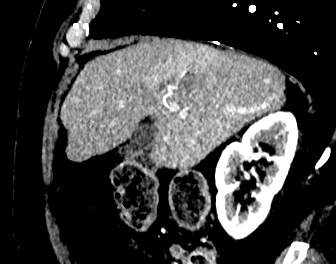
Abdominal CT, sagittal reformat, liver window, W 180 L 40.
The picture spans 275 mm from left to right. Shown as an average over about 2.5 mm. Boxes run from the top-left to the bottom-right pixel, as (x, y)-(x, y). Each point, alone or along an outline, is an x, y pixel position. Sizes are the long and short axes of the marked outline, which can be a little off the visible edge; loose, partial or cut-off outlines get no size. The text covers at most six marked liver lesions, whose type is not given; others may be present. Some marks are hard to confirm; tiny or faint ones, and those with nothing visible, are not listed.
Description: Hypoattenuating focal lesion in the right hepatic lobe. It is hypoattenuating to the liver parenchyma by about 20 HU (45 versus 65 HU). Position: (185, 79).
Impression: Hypoattenuating focal lesion in the right hepatic lobe on this plane.